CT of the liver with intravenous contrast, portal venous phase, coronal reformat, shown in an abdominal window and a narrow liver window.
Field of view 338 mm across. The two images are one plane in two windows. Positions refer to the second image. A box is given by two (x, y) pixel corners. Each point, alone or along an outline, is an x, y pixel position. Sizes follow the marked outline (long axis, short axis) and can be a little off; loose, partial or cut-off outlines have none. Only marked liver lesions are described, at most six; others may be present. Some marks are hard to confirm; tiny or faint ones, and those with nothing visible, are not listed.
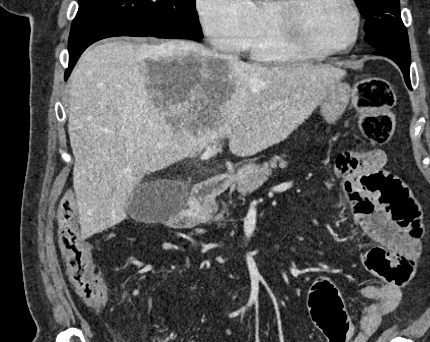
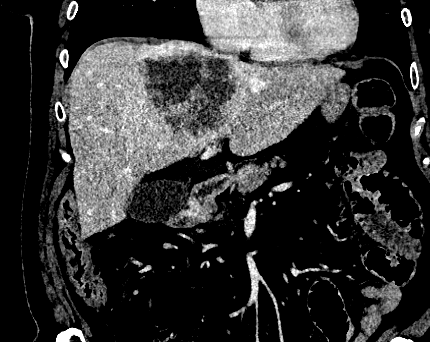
Large hypoattenuating mass lesion in the liver. Its attenuation is about 55 HU; the adjacent liver is about 115 HU. It is partially enhancing, ranging from about 15 to 135 HU. It is well defined. Location on the image: (187, 88).